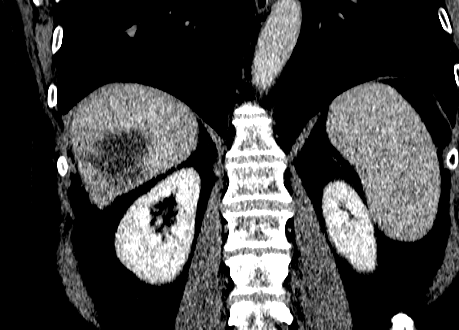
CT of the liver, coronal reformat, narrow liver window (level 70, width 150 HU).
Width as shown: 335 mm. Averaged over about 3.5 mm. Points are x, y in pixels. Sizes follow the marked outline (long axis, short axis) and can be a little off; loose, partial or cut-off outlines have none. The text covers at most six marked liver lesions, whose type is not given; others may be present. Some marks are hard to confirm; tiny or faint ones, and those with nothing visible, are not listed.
FINDINGS: A hypoattenuating mass lesion is seen in the right lobe; it measures about 42 by 37 mm on this plane. Its attenuation is about 30 HU; the adjacent liver is about 80 HU.
Impression: Hypoattenuating mass lesion in the right lobe, up to 4.2 cm here.